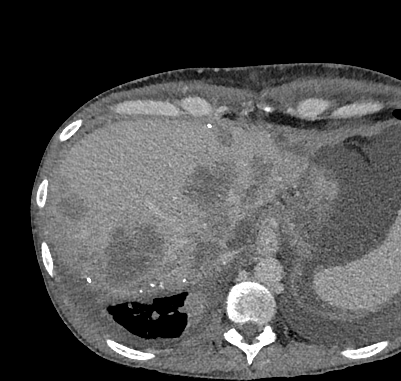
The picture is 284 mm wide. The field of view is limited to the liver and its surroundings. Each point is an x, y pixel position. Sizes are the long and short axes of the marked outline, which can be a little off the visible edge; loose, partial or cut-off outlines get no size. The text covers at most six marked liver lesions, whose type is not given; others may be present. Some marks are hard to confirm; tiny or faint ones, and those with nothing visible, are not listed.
Liver CT with intravenous contrast, portal venous phase, axial slice, abdominal window (level 60, width 360 HU).
Three marked liver lesions are seen on this slice. (1) Large hypoattenuating, poorly enhancing mass in the liver, at (134, 254). (2) 22 x 20 mm hypoattenuating lesion in the right lobe, at (72, 207). (3) 13 x 11 mm round hypoattenuating, poorly enhancing focal lesion in the left liver lobe, at (224, 137). Lesion 1's attenuation is about 45 HU; the adjacent liver is about 80 HU. Its outline is notched, as when neighboring lesions touch.